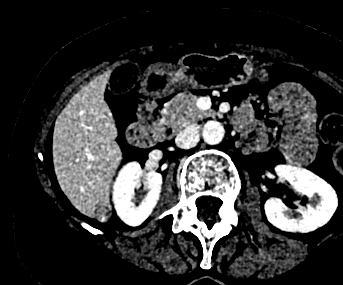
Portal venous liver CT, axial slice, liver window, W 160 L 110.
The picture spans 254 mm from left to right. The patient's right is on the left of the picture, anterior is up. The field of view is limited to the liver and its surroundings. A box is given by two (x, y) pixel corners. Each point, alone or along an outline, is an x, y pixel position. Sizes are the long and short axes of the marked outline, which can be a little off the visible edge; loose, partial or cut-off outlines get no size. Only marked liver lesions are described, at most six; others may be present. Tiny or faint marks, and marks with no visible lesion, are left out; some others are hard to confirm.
{"findings": "A round hypoattenuating lesion is seen in the right lobe, toward the back; it measures about 11 x 10 mm on this slice.", "appearance": "Its attenuation is about 100 HU; the adjacent liver is about 125 HU.", "position": "(94, 205)-(107, 217).", "impression": "Round hypoattenuating lesion in the right lobe, 1.1 cm on this slice."}